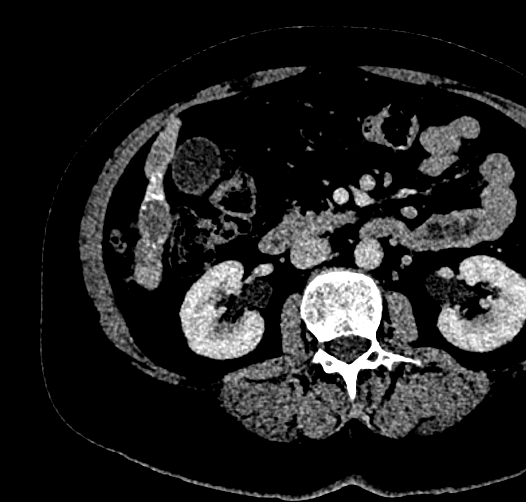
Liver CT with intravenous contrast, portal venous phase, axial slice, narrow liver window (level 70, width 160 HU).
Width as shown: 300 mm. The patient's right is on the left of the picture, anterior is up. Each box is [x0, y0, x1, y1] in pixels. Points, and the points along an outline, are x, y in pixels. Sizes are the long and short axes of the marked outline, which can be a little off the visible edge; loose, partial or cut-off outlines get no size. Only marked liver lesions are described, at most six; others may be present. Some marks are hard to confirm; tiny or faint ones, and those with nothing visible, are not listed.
FINDINGS: Two marked liver lesions are seen on this slice. (1) Ovoid focal lesion, 2.5 x 1.4 cm, in the right liver lobe, abutting the liver capsule, within [143, 198, 168, 240]. (2) Mildly hypoattenuating lesion, in the right lobe, subcapsular, at (156, 155).
Conclusion: Multiple liver lesions in the right lobe, up to 2.5 cm here.